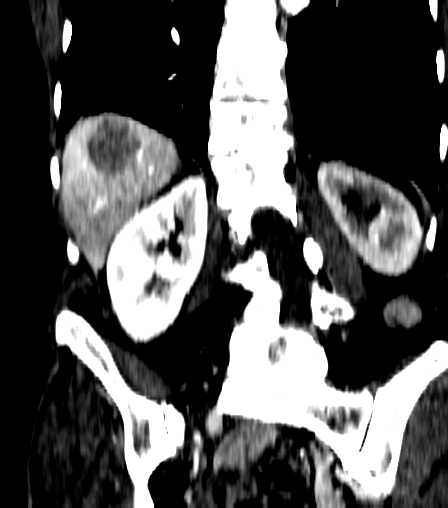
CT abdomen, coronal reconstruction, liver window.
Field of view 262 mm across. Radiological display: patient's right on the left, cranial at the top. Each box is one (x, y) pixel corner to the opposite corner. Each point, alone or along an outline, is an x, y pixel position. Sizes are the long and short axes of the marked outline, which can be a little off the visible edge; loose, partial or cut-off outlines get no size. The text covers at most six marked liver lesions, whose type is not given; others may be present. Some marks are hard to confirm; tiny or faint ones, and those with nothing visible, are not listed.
There is a round hypoattenuating lesion in the right lobe, measuring about 34 by 31 mm. It measures about 80 HU against about 140 HU in the liver around it. Its bounding box is (87, 119) to (138, 174).